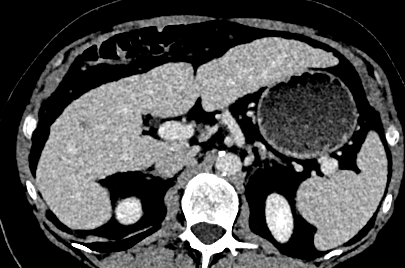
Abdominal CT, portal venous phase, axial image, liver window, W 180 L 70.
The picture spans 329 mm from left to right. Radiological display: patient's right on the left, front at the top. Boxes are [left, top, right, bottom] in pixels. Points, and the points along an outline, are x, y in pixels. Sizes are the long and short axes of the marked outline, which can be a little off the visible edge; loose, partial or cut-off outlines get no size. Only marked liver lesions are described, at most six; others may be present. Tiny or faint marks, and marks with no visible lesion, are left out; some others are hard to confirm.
FINDINGS: There is a hypoattenuating lesion in the right hepatic lobe, measuring about 8 mm. Location on the image: [80, 120, 89, 128].
Conclusion: Hypoattenuating lesion in the right hepatic lobe, up to 8 mm here.